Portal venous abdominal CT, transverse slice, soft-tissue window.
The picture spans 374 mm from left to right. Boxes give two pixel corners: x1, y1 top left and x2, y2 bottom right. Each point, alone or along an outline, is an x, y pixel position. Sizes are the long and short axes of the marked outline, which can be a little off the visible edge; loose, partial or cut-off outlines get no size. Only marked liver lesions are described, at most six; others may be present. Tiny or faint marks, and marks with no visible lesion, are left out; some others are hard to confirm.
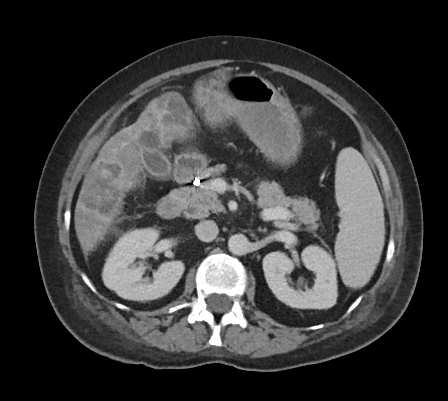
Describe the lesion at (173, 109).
Rounded hypoattenuating lesion mostly in the left hepatic lobe, subcapsular. It is larger on the slices above. It measures about 25 HU against about 65 HU in the liver around it.
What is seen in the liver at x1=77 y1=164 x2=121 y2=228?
Hypoattenuating mass in the right lobe, subcapsular, about 62 x 34 mm. It is hypoattenuating to the liver parenchyma by about 20 HU (40 versus 60 HU).
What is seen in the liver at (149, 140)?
Round hypoattenuating lesion in the liver. It is larger on the slices above. It measures about 10 HU against about 65 HU in the liver around it.